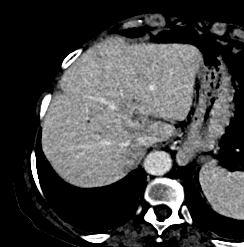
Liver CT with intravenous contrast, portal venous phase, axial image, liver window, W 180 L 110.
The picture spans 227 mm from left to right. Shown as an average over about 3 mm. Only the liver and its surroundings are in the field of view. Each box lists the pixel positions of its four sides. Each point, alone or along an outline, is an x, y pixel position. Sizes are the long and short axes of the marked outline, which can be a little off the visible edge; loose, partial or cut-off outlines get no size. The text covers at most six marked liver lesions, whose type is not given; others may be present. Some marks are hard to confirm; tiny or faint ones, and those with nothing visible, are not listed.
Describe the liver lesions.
There is a hypoattenuating lesion in the liver.
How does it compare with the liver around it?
It measures about 95 HU against about 115 HU in the liver around it.
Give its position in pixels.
Location on the image: (137, 116).